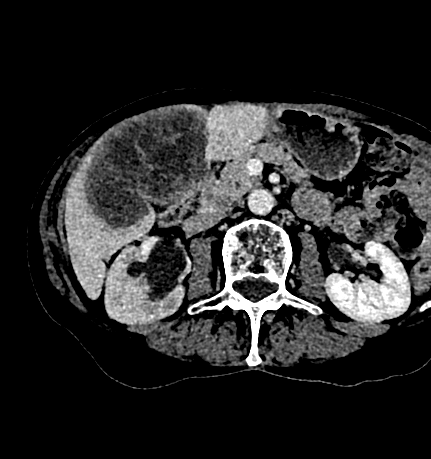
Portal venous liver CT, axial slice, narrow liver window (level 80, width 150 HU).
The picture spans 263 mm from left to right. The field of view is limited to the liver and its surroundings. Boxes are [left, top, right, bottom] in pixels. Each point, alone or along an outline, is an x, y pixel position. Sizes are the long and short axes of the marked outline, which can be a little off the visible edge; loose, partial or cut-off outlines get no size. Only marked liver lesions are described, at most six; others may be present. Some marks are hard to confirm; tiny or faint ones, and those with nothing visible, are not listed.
{"findings": "Hypoattenuating, poorly enhancing mass mainly in the right lobe, about 8.9 x 5.8 cm.", "appearance": "It is hypoattenuating to the liver parenchyma by about 60 HU (40 versus 100 HU).", "position": "179,108 197,112 204,121 206,130 205,158 209,170 203,168 198,181 181,195 176,197 161,196 161,205 155,205 135,224 120,228 107,225 93,212 86,199 84,180 94,151 120,124 138,117 170,112.", "impression": "Hypoattenuating, poorly enhancing mass mainly in the right lobe, 8.9 cm on this slice."}